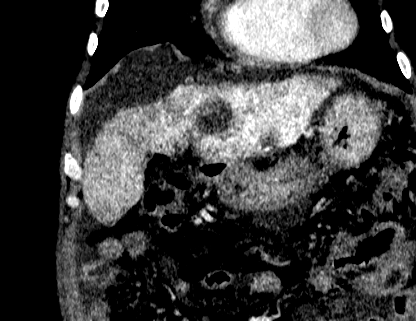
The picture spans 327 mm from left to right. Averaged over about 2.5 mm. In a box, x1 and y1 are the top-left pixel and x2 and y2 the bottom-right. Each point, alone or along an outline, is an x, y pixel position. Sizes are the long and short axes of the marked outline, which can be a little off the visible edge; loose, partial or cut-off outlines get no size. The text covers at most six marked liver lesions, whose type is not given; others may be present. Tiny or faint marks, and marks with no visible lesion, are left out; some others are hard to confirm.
CT of the liver with intravenous contrast, portal venous phase, coronal reformat, narrow liver window (level 70, width 160 HU).
Findings: Two focal liver lesions are marked on this plane. (1) 32 by 30 mm round hypoattenuating mass in the left lobe, outline 212,98 224,99 229,104 232,112 232,120 228,128 222,131 221,133 204,134 201,133 194,124 193,112 200,104. (2) Round poorly enhancing, hypoattenuating focal lesion in the left lobe, at (268, 140). This plane passes near its edge. Lesion 1 is hypoattenuating to the liver parenchyma by about 70 HU (35 versus 105 HU). It enhances only in part, measuring from about 10 to 65 HU.
IMPRESSION: Multiple liver lesions in the left lobe, up to 3.2 cm here.